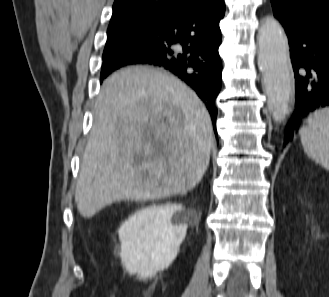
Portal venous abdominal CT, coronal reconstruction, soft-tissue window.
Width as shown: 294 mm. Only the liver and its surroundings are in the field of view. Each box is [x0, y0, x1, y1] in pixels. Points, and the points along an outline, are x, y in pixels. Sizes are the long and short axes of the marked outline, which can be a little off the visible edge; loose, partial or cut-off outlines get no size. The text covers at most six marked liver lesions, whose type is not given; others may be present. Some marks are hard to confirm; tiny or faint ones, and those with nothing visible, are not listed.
FINDINGS: Rounded hypoattenuating mass in the right lobe, about 9.4 x 8.4 cm. It measures about 70 HU against about 95 HU in the liver around it. It enhances only in part, measuring from about 35 to 95 HU. Position: [113, 96, 203, 191].
Summary: Rounded hypoattenuating mass in the right lobe, 9.4 cm on this plane.